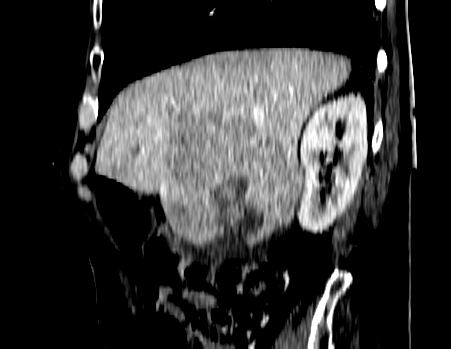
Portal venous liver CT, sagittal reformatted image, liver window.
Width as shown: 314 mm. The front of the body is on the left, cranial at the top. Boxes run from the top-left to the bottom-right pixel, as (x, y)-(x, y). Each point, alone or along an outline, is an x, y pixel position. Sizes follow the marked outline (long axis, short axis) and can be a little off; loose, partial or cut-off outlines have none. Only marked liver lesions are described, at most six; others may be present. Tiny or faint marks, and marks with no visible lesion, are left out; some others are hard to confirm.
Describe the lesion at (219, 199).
Large hypoattenuating lesion mostly in the right hepatic lobe. It measures about 85 HU against about 110 HU in the liver around it. It is partially enhancing, ranging from about 30 to 110 HU.
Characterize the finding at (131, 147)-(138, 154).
Hypoattenuating focal lesion in the liver, about 7 by 5 mm. It is too small to characterize.